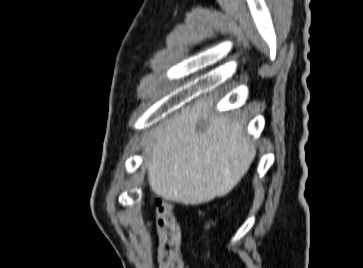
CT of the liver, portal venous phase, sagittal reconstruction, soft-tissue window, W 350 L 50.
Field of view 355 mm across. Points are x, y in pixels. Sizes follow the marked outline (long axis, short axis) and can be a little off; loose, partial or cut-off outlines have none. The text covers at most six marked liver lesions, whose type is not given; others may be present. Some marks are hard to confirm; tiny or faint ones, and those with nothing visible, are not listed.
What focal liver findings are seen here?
A poorly enhancing, hypoattenuating lesion is seen in the right liver lobe.
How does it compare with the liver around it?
Its attenuation is about 45 HU; the adjacent liver is about 95 HU.
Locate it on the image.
Position: (202, 127).